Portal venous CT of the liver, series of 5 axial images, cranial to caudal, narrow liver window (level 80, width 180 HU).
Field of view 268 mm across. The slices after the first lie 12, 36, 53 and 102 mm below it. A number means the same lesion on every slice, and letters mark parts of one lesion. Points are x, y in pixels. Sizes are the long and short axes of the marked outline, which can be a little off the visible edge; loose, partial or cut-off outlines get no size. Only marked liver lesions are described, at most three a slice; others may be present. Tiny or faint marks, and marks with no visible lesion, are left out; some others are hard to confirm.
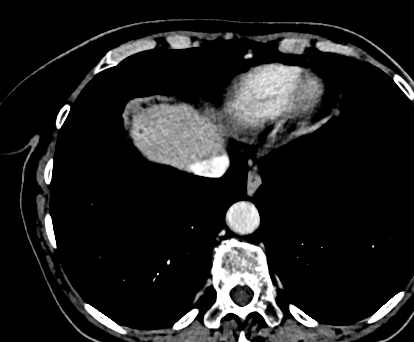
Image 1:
(1) There is a hypoattenuating lesion in the liver, measuring about 4 mm. It is too small to characterize. Location on the image: (141, 131).
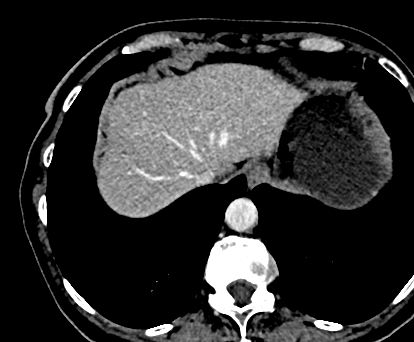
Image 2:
No focal liver lesion is marked on this slice. Liver attenuation is about 95 HU.
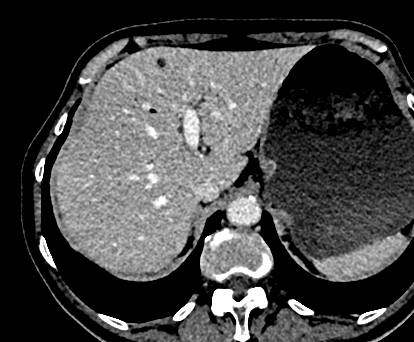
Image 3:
(2) This slice shows a hypoattenuating focal lesion in the liver, about 6 mm. At this size it is too small to characterize. Location on the image: (161, 63).
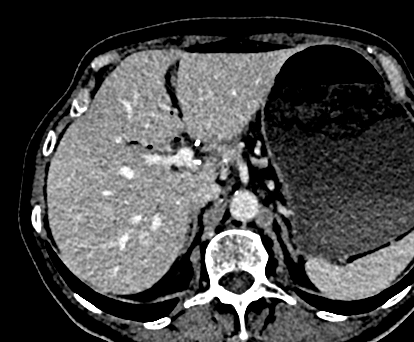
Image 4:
No marked lesion here. Liver attenuation is about 95 HU.
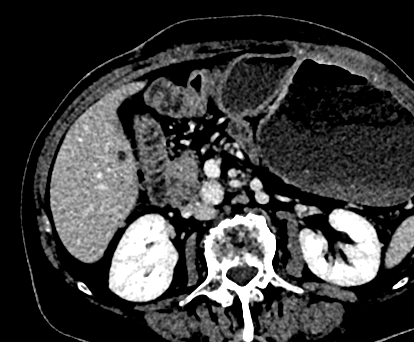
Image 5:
(3) There is a hypoattenuating lesion in the right lobe, measuring about 7 mm. It is too small to characterize. Position: (122, 155).
Impression: Three marked liver lesions are seen on these slices.